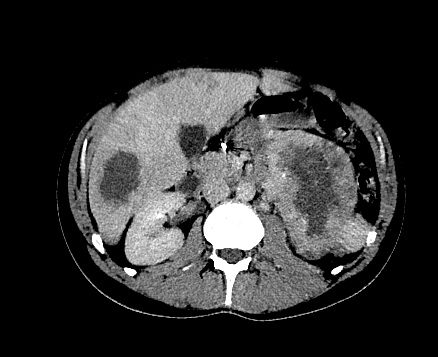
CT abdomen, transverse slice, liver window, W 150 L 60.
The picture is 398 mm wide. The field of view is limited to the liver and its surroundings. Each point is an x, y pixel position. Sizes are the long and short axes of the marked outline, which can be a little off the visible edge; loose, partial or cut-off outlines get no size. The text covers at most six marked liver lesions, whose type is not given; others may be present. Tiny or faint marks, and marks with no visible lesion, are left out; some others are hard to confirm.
- Findings: Hypoattenuating mass in the right liver lobe, about 5.1 x 3.8 cm.
- Appearance: Its attenuation is about 30 HU; the adjacent liver is about 75 HU.
- Impression: Hypoattenuating mass, 5.1 cm, in the right liver lobe.